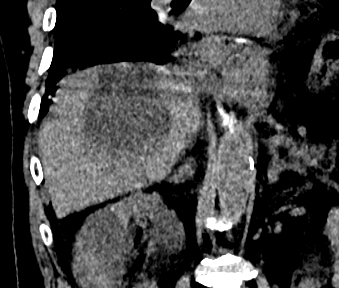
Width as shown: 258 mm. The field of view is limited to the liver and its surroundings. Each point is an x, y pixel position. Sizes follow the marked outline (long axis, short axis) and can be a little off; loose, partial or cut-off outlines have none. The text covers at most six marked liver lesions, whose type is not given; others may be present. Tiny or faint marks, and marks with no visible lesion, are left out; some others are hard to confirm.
Abdominal CT, coronal reformatted image, liver window.
{"findings": "Lesion in the right lobe, subcapsular, about 8.1 x 6.7 cm.", "impression": "Lesion in the right lobe, up to 8.1 cm here."}